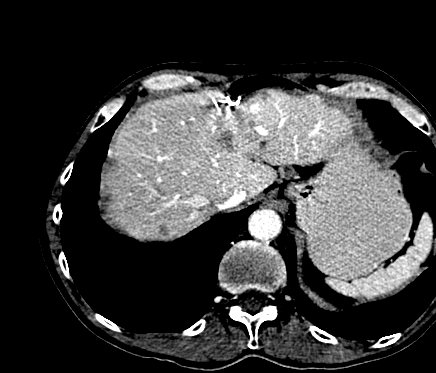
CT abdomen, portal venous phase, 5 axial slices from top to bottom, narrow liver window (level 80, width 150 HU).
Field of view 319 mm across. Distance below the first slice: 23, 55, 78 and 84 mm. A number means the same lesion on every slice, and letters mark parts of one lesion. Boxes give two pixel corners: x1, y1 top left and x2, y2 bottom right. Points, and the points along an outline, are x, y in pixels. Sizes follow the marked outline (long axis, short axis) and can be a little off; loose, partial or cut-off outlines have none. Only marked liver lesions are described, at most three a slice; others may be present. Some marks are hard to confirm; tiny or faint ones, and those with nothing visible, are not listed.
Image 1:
Four marked liver lesions are seen on this slice. (1) 16 by 11 mm oval hypoattenuating lesion in the left liver lobe, within x1=219 y1=131 x2=236 y2=151. (2) 6 mm hypoattenuating focal lesion in the left lobe, within x1=261 y1=91 x2=267 y2=99. (3) Hypoattenuating focal lesion, 6 mm, in the right hepatic lobe, within x1=160 y1=226 x2=166 y2=233. Lesions 2 and 3 are too small to characterize. Lesion 1's attenuation is about 75 HU; the adjacent liver is about 110 HU.
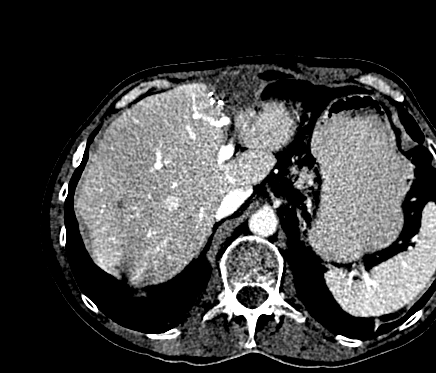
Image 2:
(4) A hypoattenuating lesion is seen in the right liver lobe; it measures about 4 mm on this slice. At this size it is too small to characterize. It lies within x1=118 y1=202 x2=122 y2=206.
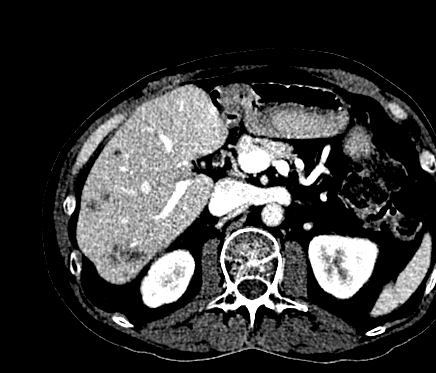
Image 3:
Four focal liver lesions are marked on this slice. (5) Hypoattenuating lesion, 25 by 11 mm, in the right lobe, within x1=110 y1=246 x2=143 y2=261. (6) Hypoattenuating lesion, 9 mm, in the right lobe, within x1=86 y1=200 x2=98 y2=210. (7) Hypoattenuating lesion, 7 mm, in the right hepatic lobe, within x1=101 y1=193 x2=109 y2=200. Lesions 6 and 7 are too small to characterize. Lesion 5 measures about 65 HU against about 105 HU in the liver around it.
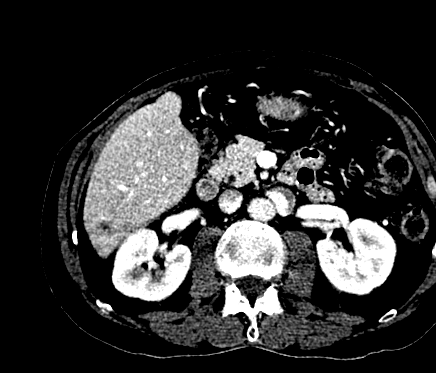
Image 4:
(8) This slice shows a hypoattenuating, poorly enhancing lesion in the right hepatic lobe, about 13 by 10 mm. It measures about 60 HU against about 100 HU in the liver around it. Its bounding box is x1=97 y1=222 x2=114 y2=235.
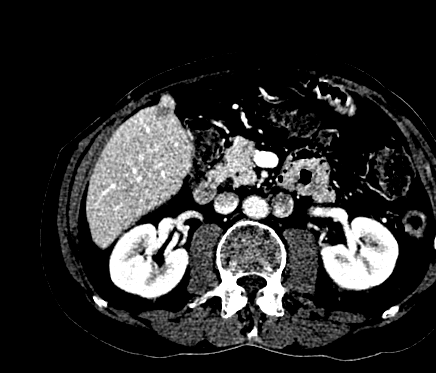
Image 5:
(9) A hypoattenuating lesion is seen in the liver; it measures about 11 by 8 mm on this slice. It is hypoattenuating to the liver parenchyma by about 40 HU (75 versus 115 HU). It lies within x1=157 y1=107 x2=170 y2=117.
Summary: More than 15 liver lesions are marked in the scan in both lobes. The largest has a longest axial diameter of 26 mm over all slices, spans 12 mm from top to bottom and holds about 1.7 mL.